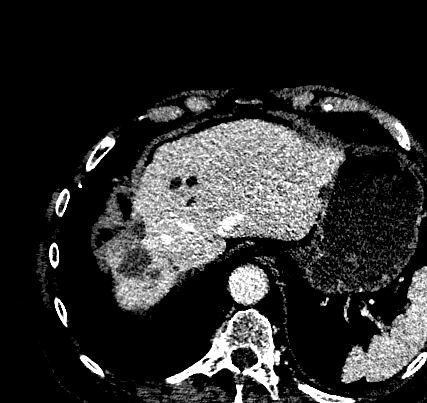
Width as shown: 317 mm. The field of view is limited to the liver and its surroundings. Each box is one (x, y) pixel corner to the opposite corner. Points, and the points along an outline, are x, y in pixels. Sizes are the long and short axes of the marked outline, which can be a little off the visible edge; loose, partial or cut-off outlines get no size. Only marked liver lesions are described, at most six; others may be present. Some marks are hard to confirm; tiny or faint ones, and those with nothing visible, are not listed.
CT of the liver with intravenous contrast, portal venous phase, axial image, narrow liver window (level 100, width 160 HU).
Description: At least four marked liver lesions are seen on this slice. (1) Hypoattenuating, poorly enhancing lesion, 32 by 25 mm, in the liver, outline 136,246 144,248 148,252 152,262 159,268 160,275 157,278 129,277 119,272 118,267 123,253. (2) 10 by 8 mm hypoattenuating lesion in the liver, outline 174,178 180,179 180,185 173,189 170,188 170,182. (3) Hypoattenuating lesion, 8 mm, in the liver, outline 189,177 195,177 196,183 193,185 188,185 186,180. (4) 7 by 4 mm hypoattenuating focal lesion in the liver, outline 190,198 194,198 194,202 188,205 187,201. Lesions 3 and 4 are too small to characterize. Lesion 1 measures about 60 HU against about 125 HU in the liver around it. Its margin is well defined.
Conclusion: Multiple liver lesions, up to 3.2 cm here. All are hypoattenuating to the liver.